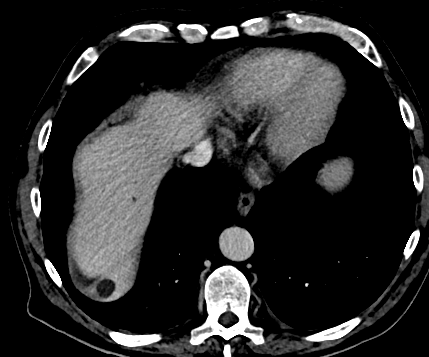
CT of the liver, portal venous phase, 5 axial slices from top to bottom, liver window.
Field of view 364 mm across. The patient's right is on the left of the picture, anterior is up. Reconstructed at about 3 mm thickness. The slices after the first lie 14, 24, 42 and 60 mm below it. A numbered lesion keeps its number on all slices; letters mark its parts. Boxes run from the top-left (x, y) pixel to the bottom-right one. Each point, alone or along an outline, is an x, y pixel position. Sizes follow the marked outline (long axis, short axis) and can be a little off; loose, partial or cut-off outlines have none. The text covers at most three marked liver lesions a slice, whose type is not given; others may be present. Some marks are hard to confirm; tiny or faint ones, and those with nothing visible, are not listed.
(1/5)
Two focal liver lesions are marked on this slice. (1) 17 by 16 mm round hypoattenuating focal lesion in the right hepatic lobe, posteriorly, within (96, 279) to (114, 297). (2) 5 mm hypoattenuating focal lesion in the right liver lobe, within (132, 197) to (136, 202). Lesion 2 is too small to characterize. Lesion 1's attenuation is about 10 HU; the adjacent liver is about 105 HU. It is well defined.
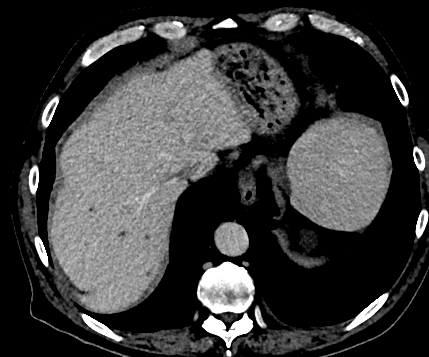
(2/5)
At least three marked liver lesions are seen on this slice. (3) Hypoattenuating lesion, 6 mm, in the right liver lobe, within (119, 231) to (125, 236). (4) 4 mm hypoattenuating lesion in the right lobe, within (145, 235) to (148, 238). (5) Hypoattenuating lesion, 4 mm, in the right lobe, within (89, 207) to (93, 210). At this size, all are too small to characterize.
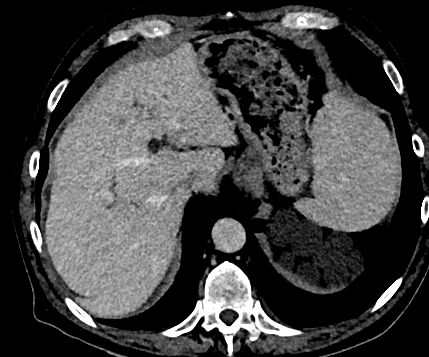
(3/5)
This slice shows two marked liver lesions. (6) Hypoattenuating focal lesion, in the liver, at (155, 145). (7) 5 mm hypoattenuating lesion in the liver, within (133, 101) to (138, 106). Lesion 7 is too small to characterize. Lesion 6 measures about 25 HU against about 100 HU in the liver around it.
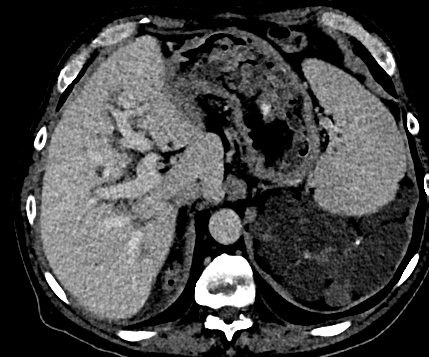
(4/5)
Two marked liver lesions are seen on this slice. (8) 8 mm hypoattenuating focal lesion in the right liver lobe, within (95, 167) to (103, 176). (9) 6 mm hypoattenuating lesion in the liver, within (168, 141) to (173, 147). Lesion 9 is too small to characterize.
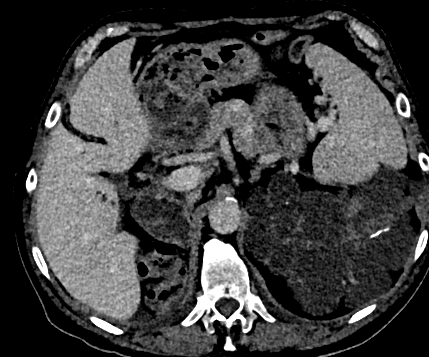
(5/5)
This slice shows at least two marked liver lesions. (10) Hypoattenuating focal lesion, 6 mm, in the right hepatic lobe, within (101, 194) to (106, 201). (11) 5 mm hypoattenuating lesion in the right liver lobe, within (111, 201) to (115, 205). At this size, both are too small to characterize.
Conclusion: More than 15 liver lesions are marked in the scan. The largest by volume is 1.7 x 1.6 x 1.7 cm in extent (transverse x anteroposterior x craniocaudal), about 2.4 mL.